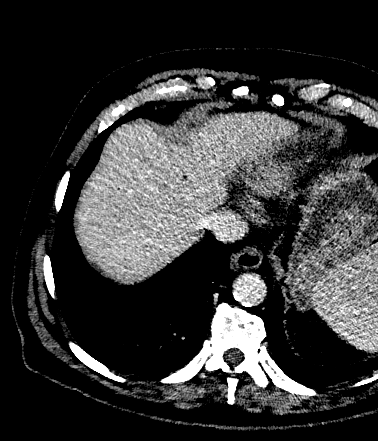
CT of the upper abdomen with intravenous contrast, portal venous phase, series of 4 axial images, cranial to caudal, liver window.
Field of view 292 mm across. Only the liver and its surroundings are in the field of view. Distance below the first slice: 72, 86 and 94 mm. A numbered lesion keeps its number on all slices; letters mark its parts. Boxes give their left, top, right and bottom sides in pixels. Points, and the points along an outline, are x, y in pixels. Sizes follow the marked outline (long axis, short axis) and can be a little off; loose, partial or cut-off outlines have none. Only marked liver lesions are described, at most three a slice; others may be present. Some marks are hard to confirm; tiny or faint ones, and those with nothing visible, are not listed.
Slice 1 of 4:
(1) A hypoattenuating lesion is seen in the liver; it measures about 5 mm on this slice. At this size it is too small to characterize. Its bounding box is left=182, top=175, right=187, bottom=180.
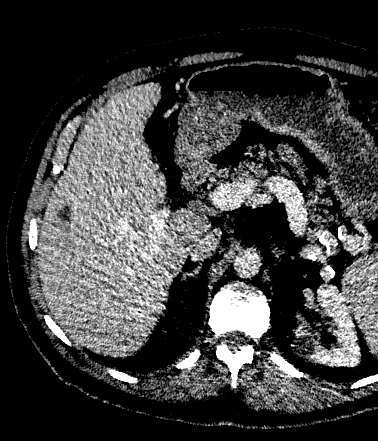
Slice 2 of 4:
(2) Rounded hypoattenuating lesion in the right liver lobe, about 12 by 10 mm. Its attenuation is about 25 HU; the adjacent liver is about 100 HU. It is well defined. Its bounding box is left=58, top=207, right=70, bottom=221.
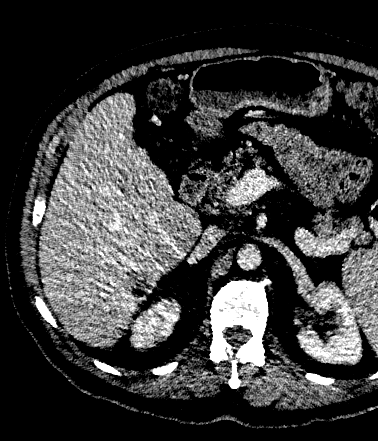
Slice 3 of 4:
(3) A hypoattenuating focal lesion is seen in the right hepatic lobe, posteriorly. Its attenuation is about 50 HU; the adjacent liver is about 105 HU. It is heterogeneous. Position: (140, 284).
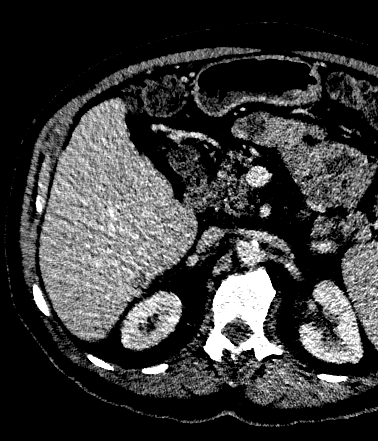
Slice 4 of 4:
(3) This slice shows an oval hypoattenuating, poorly enhancing lesion in the right lobe, about 13 by 10 mm. It is hypoattenuating to the liver parenchyma by about 40 HU (60 versus 100 HU). Its bounding box is left=133, top=273, right=146, bottom=289.
IMPRESSION: Three marked liver lesions are seen on these slices.